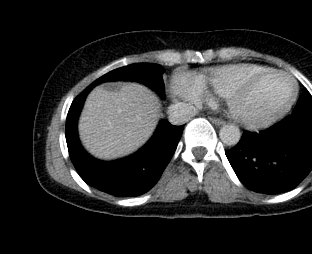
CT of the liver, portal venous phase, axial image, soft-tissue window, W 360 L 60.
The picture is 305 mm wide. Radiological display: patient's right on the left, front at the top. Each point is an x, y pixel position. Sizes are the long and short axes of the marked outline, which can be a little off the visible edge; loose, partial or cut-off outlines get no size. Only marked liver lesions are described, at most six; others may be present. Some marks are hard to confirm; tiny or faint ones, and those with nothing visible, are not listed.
- Findings: There is an oval hypoattenuating lesion in the right liver lobe, toward the front, measuring about 17 x 11 mm.
- Appearance: It is hypoattenuating to the liver parenchyma by about 60 HU (35 versus 95 HU). Its margin is well defined.
- Impression: Oval hypoattenuating lesion in the right liver lobe, up to 1.7 cm here.